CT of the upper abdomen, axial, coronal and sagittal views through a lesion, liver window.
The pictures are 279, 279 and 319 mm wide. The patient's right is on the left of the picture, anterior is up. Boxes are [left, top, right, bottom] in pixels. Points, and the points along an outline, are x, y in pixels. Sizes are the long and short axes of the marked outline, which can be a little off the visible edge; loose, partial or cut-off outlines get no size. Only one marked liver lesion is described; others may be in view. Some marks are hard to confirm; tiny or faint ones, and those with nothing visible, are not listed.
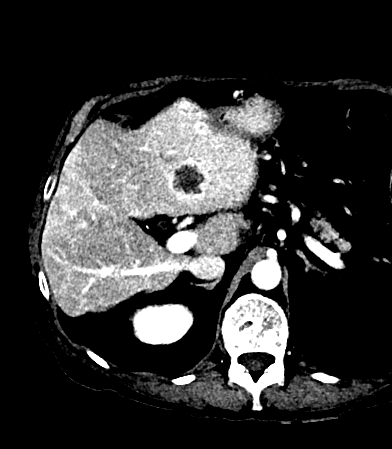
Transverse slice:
A round hypoattenuating focal lesion is seen in the liver; it measures about 23 by 21 mm on this slice. It is hypoattenuating to the liver parenchyma by about 85 HU (60 versus 145 HU). It is well defined. Position: [173, 165, 202, 192].
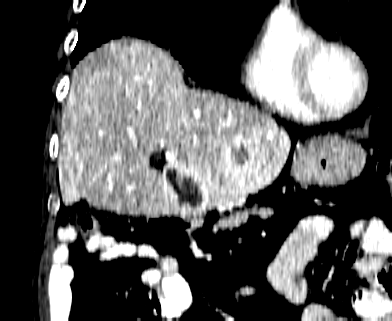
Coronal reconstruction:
34 by 19 mm overall. Location on the image: [166, 169, 201, 206].
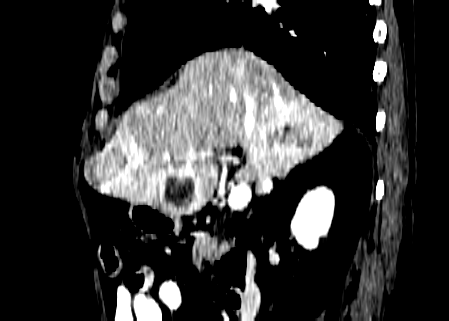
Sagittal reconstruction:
26 by 24 mm. It lies within [165, 177, 193, 206].
Impression: The lesion is 2.6 x 2.1 x 2.7 cm in extent (transverse x anteroposterior x craniocaudal), about 6.5 mL.